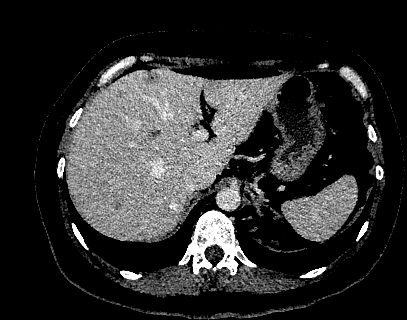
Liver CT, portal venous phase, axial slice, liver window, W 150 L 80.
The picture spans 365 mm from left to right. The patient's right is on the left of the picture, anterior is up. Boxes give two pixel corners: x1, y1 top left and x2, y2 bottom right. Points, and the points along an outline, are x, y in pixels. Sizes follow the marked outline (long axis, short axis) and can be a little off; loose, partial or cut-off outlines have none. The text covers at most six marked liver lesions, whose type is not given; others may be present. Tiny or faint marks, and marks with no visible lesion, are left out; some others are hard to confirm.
This slice shows at least two marked liver lesions. (1) Hypoattenuating focal lesion, 14 x 11 mm, in the liver, within x1=145 y1=72 x2=159 y2=83. (2) 9 x 7 mm hypoattenuating focal lesion in the liver, within x1=150 y1=130 x2=159 y2=137. Lesion 1 measures about 75 HU against about 100 HU in the liver around it.